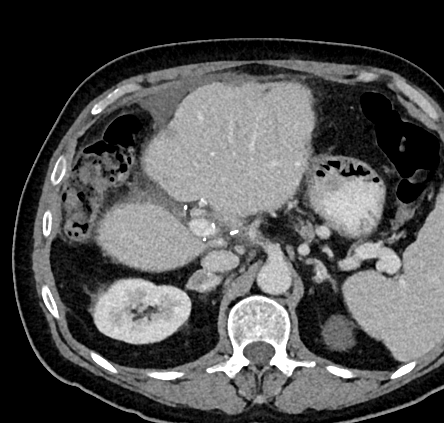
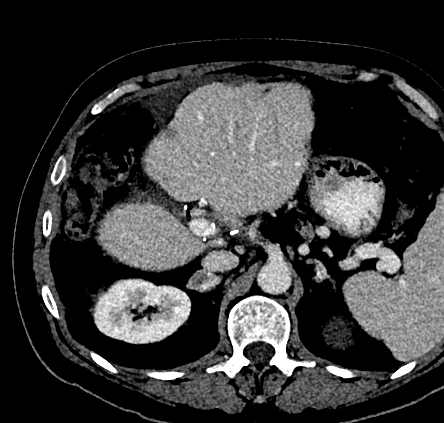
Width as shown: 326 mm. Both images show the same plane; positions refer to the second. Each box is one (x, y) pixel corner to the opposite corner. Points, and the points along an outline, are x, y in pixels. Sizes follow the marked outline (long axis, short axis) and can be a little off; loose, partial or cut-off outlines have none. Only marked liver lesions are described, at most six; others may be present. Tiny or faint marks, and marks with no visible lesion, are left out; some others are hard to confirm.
Portal venous CT of the liver, transverse slice, shown in an abdominal window and a narrow liver window.
{"findings": "This slice shows a hypoattenuating lesion in the liver.", "position": "(171, 132).", "impression": "Hypoattenuating lesion in the liver."}